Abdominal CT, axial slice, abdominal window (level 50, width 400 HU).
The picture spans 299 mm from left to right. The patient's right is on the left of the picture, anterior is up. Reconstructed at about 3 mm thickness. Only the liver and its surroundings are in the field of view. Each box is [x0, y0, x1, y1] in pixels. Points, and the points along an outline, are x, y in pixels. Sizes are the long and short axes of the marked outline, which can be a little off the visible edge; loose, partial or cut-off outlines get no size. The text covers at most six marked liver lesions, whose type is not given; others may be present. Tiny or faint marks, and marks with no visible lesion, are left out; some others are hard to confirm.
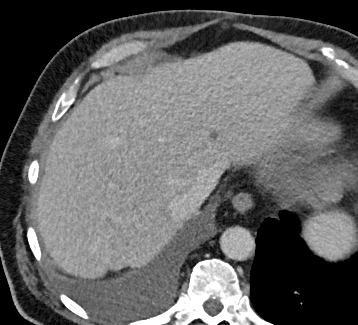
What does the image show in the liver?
A hypoattenuating lesion is seen in the left lobe; it measures about 8 mm on this slice. At this size it is too small to characterize.
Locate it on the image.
Position: [209, 131, 217, 139].